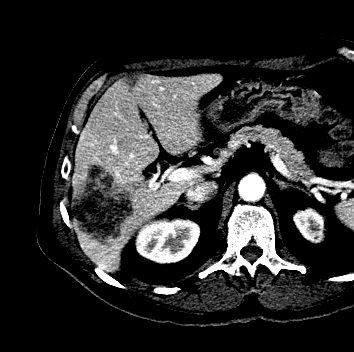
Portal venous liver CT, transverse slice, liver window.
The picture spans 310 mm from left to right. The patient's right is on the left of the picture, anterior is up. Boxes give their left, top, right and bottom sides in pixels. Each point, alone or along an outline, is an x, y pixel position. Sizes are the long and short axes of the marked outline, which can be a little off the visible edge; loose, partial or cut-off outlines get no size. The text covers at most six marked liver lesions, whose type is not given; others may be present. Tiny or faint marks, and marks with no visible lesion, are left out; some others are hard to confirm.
{"findings": "This slice shows a hypoattenuating mass in the right liver lobe, about 68 by 54 mm.", "appearance": "It is hypoattenuating to the liver parenchyma by about 75 HU (45 versus 120 HU). It enhances only in part, measuring from about 20 to 85 HU.", "position": "left=71, top=165, right=132, bottom=241.", "impression": "Hypoattenuating mass in the right liver lobe, up to 6.8 cm here."}